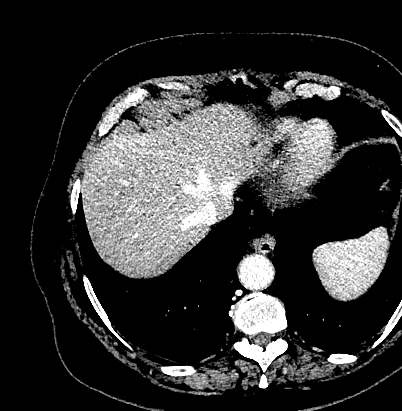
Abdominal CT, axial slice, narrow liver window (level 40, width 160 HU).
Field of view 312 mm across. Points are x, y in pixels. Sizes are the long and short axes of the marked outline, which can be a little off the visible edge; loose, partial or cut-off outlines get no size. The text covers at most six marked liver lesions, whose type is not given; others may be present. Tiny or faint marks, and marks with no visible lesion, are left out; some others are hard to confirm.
{"findings": "There is a hypoattenuating lesion in the left liver lobe, measuring about 5 mm. It is too small to characterize.", "position": "(253, 143).", "impression": "Hypoattenuating lesion, 5 mm, in the left liver lobe."}